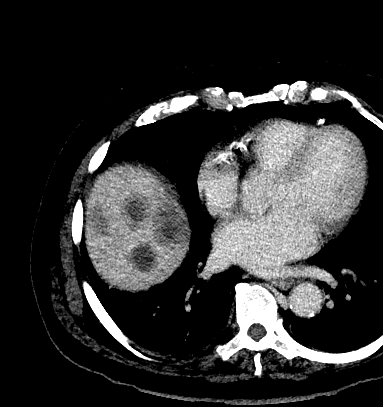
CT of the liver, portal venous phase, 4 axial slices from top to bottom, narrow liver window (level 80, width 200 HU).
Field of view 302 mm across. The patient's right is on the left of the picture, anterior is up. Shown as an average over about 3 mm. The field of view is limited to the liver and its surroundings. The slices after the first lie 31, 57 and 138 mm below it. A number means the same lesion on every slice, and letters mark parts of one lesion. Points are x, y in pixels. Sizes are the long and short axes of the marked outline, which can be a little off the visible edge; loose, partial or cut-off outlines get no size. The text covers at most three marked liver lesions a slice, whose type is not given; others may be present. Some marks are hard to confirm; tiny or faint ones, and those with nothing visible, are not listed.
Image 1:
There are three marked areas on this slice; they are parts of two liver lesions. (1a) Large lobulated hypoattenuating part, mainly in the right lobe, subcapsular, at (163, 213). (2) 2.3 x 2.2 cm round hypoattenuating, poorly enhancing lesion in the right hepatic lobe, at (143, 258). (1b) 2.6 x 1.8 cm hypoattenuating part in the right lobe, at (99, 222). Part 1a's attenuation is about 60 HU; the adjacent liver is about 100 HU. It is partially enhancing, ranging from about 30 to 90 HU.
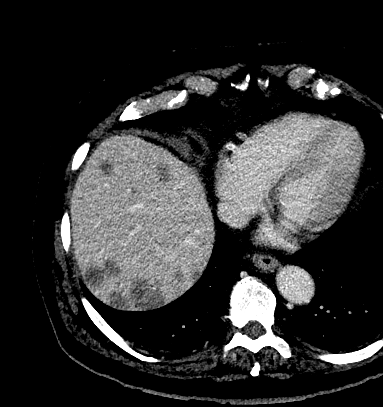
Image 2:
There are six marked areas on this slice; they are parts of three liver lesions. (3a) Hypoattenuating, poorly enhancing part, in the right hepatic lobe, posteriorly, subcapsular, at (144, 294). This slice passes near its upper end. (3b) Poorly enhancing, hypoattenuating part, in the right lobe, posteriorly, abutting the liver capsule, at (94, 276). It is larger on the slices below. (1) Oval hypoattenuating lesion, in the liver, at (164, 173). This slice passes near its lower end. Part 3a is hypoattenuating to the liver parenchyma by about 35 HU (60 versus 95 HU).
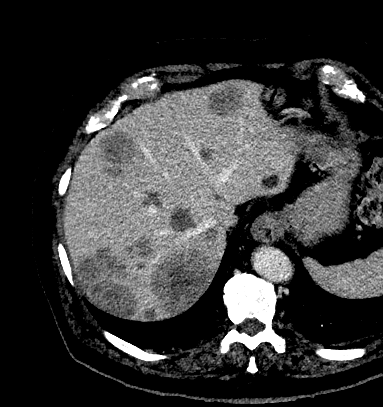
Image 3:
This slice shows ten marked areas, which belong to seven liver lesions. (3a) Oval poorly enhancing, hypoattenuating part, 5.9 x 4.2 cm, mainly in the right lobe, subcapsular, at (177, 280). (3b) 6.0 x 4.0 cm poorly enhancing, hypoattenuating part in the right hepatic lobe, posteriorly, subcapsular, at (111, 282). (4) Hypoattenuating mass, 3.8 x 3.1 cm, in the right hepatic lobe, toward the front, at (117, 149). Part 3a is hypoattenuating to the liver parenchyma by about 40 HU (55 versus 95 HU).
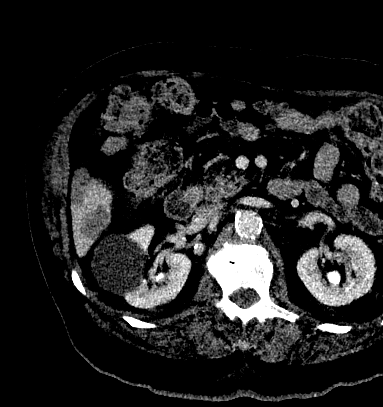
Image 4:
Two focal liver lesions are marked on this slice. (5) 2.7 x 1.8 cm oval poorly enhancing, hypoattenuating lesion in the right lobe, abutting the liver capsule, at (93, 224). (6) Hypoattenuating, poorly enhancing lesion in the right lobe, subcapsular, at (81, 181). It is larger on the slices above. Lesion 5 measures about 55 HU against about 95 HU in the liver around it.
Conclusion: More than 15 liver lesions are marked in the scan in both lobes. The largest is 11.8 x 10.8 x 11.7 cm in extent (transverse x anteroposterior x craniocaudal), about 260 mL.